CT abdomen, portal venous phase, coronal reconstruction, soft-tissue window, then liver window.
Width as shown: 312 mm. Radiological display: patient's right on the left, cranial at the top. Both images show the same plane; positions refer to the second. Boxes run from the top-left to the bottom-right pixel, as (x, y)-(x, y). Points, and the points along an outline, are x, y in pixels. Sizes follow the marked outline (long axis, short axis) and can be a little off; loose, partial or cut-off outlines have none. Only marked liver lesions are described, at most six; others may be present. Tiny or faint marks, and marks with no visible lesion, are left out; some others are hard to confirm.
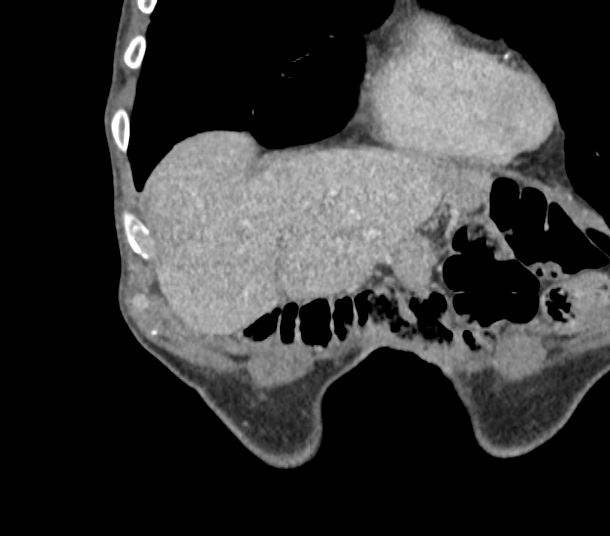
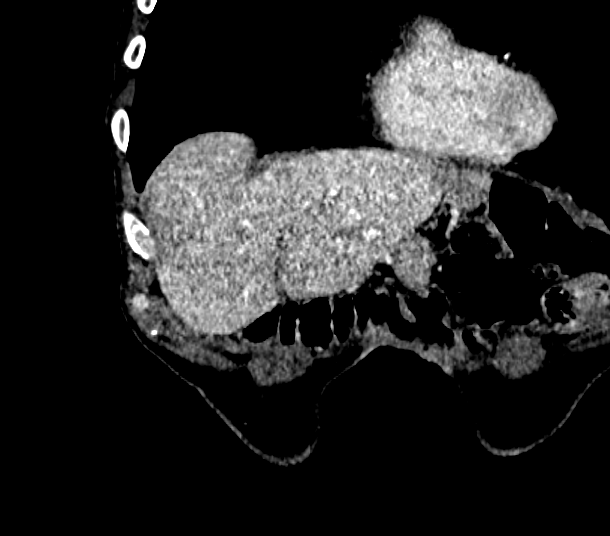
- Findings: Hypoattenuating lesion in the left hepatic lobe.
- Appearance: It measures about 75 HU against about 95 HU in the liver around it.
- Position: It lies at (441, 173).
- Impression: Hypoattenuating lesion in the left hepatic lobe.